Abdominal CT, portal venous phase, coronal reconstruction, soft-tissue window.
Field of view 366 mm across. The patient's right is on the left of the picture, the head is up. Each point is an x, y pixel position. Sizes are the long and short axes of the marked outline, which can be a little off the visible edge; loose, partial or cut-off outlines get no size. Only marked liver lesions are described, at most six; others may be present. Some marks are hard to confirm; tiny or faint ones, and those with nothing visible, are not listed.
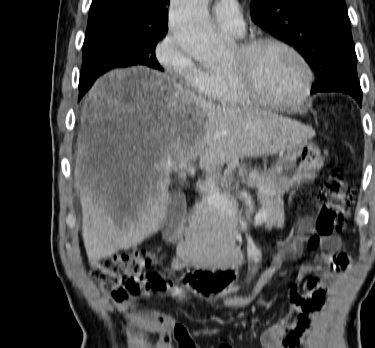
Description: This plane shows a large hypoattenuating, poorly enhancing mass mostly in the right hepatic lobe, subcapsular. Its attenuation is about 35 HU; the adjacent liver is about 90 HU. Position: (135, 117).
Impression: Large hypoattenuating, poorly enhancing mass mostly in the right hepatic lobe on this plane.